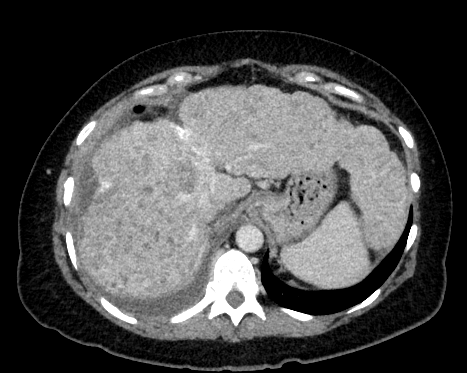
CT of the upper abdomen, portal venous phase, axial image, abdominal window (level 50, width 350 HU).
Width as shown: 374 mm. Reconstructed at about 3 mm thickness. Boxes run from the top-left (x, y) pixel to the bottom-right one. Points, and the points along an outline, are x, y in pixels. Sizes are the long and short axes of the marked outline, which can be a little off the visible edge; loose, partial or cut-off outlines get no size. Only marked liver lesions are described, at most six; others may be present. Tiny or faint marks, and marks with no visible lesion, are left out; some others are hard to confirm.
Findings: This slice shows at least six marked areas, which belong to at least four liver lesions. (1a) Hypoattenuating part in the liver, at (183, 176). (2) Hypoattenuating lesion, in the left lobe, at (197, 112). (1b) 9 mm hypoattenuating part in the right hepatic lobe, within (143, 186) to (153, 195). (3) Hypoattenuating focal lesion, in the liver, at (146, 159). (1c) Hypoattenuating part, 6 by 4 mm, in the right hepatic lobe, within (140, 204) to (146, 208). (4) Hypoattenuating lesion, 5 by 3 mm, in the liver, within (150, 136) to (155, 139). Lesion 4 is too small to characterize. Part 1a is hypoattenuating to the liver parenchyma by about 30 HU (90 versus 120 HU).
Impression: Multiple liver lesions in both lobes. All are hypoattenuating to the liver.